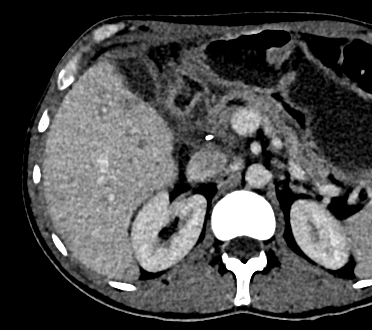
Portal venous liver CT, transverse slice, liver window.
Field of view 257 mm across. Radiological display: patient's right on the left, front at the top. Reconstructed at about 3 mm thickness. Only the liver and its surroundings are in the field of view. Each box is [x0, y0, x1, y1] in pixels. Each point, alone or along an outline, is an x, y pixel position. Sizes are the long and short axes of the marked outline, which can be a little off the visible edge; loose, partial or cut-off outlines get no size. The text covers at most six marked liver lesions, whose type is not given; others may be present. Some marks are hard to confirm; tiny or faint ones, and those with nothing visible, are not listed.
Findings: This slice shows at least two marked liver lesions. (1) Hypoattenuating focal lesion in the right hepatic lobe, toward the front, at (130, 103). (2) Hypoattenuating lesion in the right lobe, at (141, 144). Lesion 1 is hypoattenuating to the liver parenchyma by about 20 HU (80 versus 100 HU).
IMPRESSION: Multiple liver lesions in the right lobe.